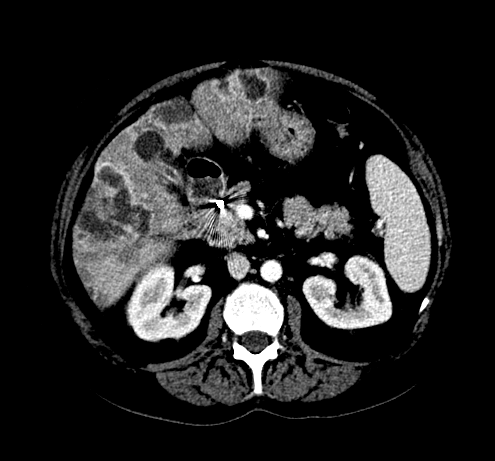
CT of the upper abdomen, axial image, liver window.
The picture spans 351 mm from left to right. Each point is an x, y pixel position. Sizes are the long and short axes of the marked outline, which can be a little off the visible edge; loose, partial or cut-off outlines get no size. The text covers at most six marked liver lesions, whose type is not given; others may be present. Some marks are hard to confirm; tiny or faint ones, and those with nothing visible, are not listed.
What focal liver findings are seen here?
This slice shows seven marked areas, which belong to four liver lesions. (1) 7.0 x 5.2 cm hypoattenuating lesion in the right liver lobe, abutting the liver capsule, at (109, 214). (2a) Hypoattenuating part, in the liver, at (150, 145). This slice passes near its lower end. (2b) Hypoattenuating part, in the liver, abutting the liver capsule, at (177, 111). It is larger on the slices above. (2c) Oval hypoattenuating part, in the left lobe, at (255, 88). This slice passes near its lower end. (2d) Hypoattenuating part, in the left liver lobe, at (223, 87). It is larger on the slices above. (3) Hypoattenuating focal lesion, in the right lobe, at (93, 256).
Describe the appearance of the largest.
Lesion 1 is hypoattenuating to the liver parenchyma by about 45 HU (45 versus 90 HU). Its attenuation is heterogeneous, from about 15 to 95 HU.